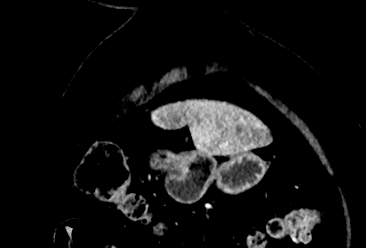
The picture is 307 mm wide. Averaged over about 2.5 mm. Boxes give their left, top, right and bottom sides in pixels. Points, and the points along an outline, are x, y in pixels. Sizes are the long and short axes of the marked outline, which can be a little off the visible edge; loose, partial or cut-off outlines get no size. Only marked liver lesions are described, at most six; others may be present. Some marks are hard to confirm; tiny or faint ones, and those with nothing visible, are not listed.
CT of the liver with intravenous contrast, portal venous phase, coronal reconstruction, narrow liver window (level 70, width 180 HU).
Description: Two focal liver lesions are marked on this plane. (1) Lobulated mass lesion with heterogeneous contrast enhancement in the left hepatic lobe, at (250, 134). This plane passes near its edge. (2) Hypoattenuating lesion, 24 x 20 mm, in the left liver lobe, subcapsular, within left=157, top=106, right=183, bottom=128. Lesion 1 may consist of adjoining lesions.
Impression: Multiple liver lesions in the left lobe.